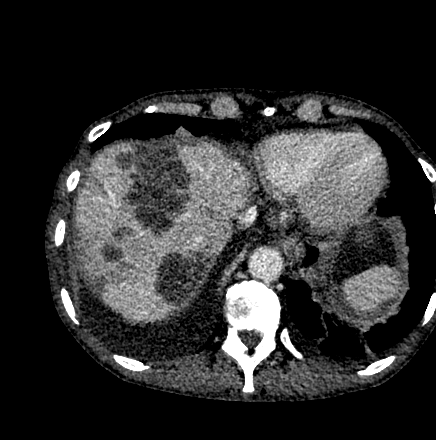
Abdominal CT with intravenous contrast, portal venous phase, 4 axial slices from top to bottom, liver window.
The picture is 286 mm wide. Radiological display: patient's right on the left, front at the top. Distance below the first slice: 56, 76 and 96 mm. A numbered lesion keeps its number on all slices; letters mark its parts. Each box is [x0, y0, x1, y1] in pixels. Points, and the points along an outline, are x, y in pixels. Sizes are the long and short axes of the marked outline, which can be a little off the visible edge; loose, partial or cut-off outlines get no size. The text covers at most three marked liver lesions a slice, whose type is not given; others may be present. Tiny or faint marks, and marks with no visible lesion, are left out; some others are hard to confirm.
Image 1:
One marked liver lesion appears as at least three separate parts on this slice. (1a) 6.4 x 4.8 cm poorly enhancing, hypoattenuating part in the liver, within [117, 138, 190, 233]. (1b) 4.0 x 3.1 cm hypoattenuating, poorly enhancing part mainly in the right lobe, within [156, 252, 209, 303]. (1c) Lobulated poorly enhancing, hypoattenuating part in the right lobe, 2.6 x 1.6 cm overall, outline 124,227 129,229 130,233 119,242 123,254 122,258 118,261 109,261 105,259 100,251 100,246 111,241 115,231. Part 1a is hypoattenuating to the liver parenchyma by about 65 HU (50 versus 115 HU).
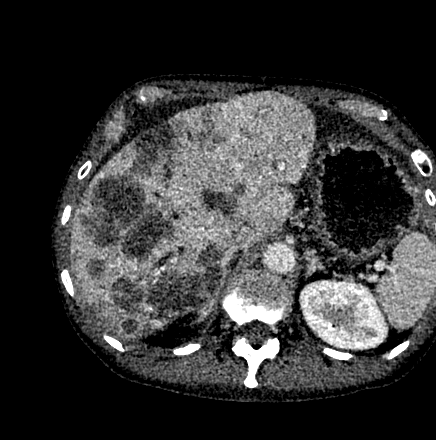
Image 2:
There are four marked areas on this slice; they are parts of two liver lesions. (1a) Large hypoattenuating part, mostly in the right hepatic lobe, at (119, 215). (1b) Hypoattenuating part mainly in the right lobe, 8.5 x 4.1 cm overall, outline 211,242 219,244 223,249 223,280 207,306 195,316 182,317 169,323 142,319 134,332 125,332 122,324 128,316 113,299 112,283 117,278 124,277 143,284 159,269 166,268 185,272 195,265 200,253. (1c) Lobulated hypoattenuating part in the liver, at (225, 202). Part 1a measures about 60 HU against about 115 HU in the liver around it. It enhances only in part, measuring from about 30 to 105 HU.
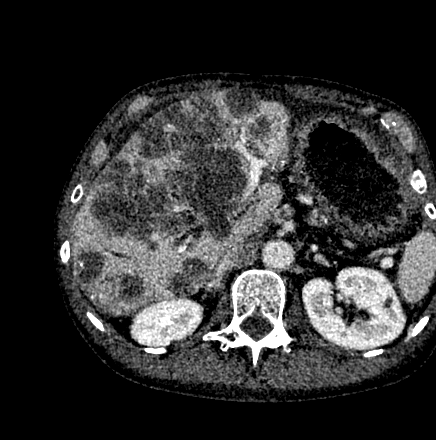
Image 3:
There are five marked areas on this slice; they are parts of two liver lesions. (1a) Hypoattenuating part in the liver, 11.2 x 8.6 cm overall, within [90, 98, 247, 249]. (1b) Poorly enhancing, hypoattenuating part in the left hepatic lobe, 4.1 x 2.2 cm overall, outline 230,86 237,93 255,93 258,100 257,113 265,116 270,124 269,131 264,137 257,138 251,135 249,132 249,125 252,118 250,116 235,117 227,111 224,105 224,92. (1c) Ovoid hypoattenuating part, 3.1 x 2.0 cm, mainly in the right lobe, within [168, 258, 212, 296]. Part 1a measures about 55 HU against about 110 HU in the liver around it. It is partially enhancing, ranging from about 30 to 95 HU.
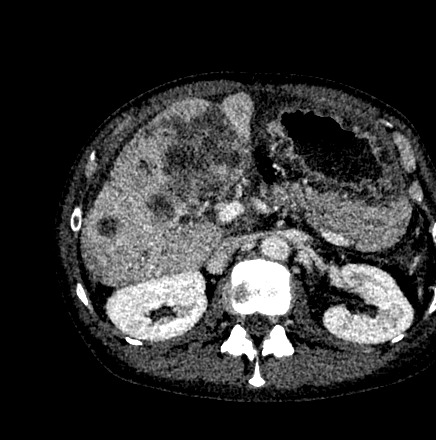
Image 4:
This slice shows at least two marked areas that join into one lesion outside it. (1a) Large lobulated hypoattenuating part in the liver, at (198, 143). (1b) Round hypoattenuating, poorly enhancing part, 1.5 x 1.3 cm, in the right lobe, within [97, 217, 119, 236]. Part 1a is hypoattenuating to the liver parenchyma by about 55 HU (60 versus 115 HU). It is partially enhancing, ranging from about 30 to 105 HU.
Summary: Marked liver lesions in both lobes, with areas that join one another between slices.